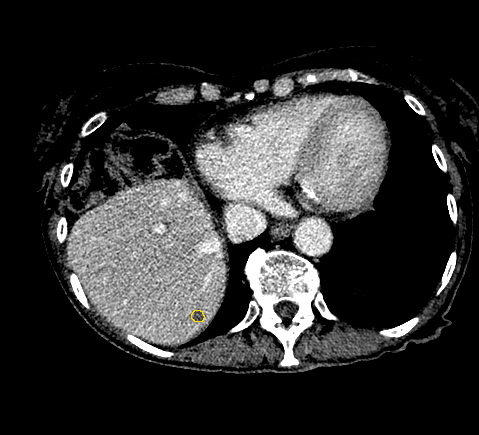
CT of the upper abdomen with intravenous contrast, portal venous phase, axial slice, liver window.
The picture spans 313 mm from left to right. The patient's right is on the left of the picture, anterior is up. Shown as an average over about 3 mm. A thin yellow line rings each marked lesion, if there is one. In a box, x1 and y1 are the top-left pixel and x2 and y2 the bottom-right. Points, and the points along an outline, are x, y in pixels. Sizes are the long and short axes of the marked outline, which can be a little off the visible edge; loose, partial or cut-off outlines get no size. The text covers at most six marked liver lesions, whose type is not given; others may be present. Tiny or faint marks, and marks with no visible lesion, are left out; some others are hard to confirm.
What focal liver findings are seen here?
Hypoattenuating lesion in the right liver lobe, posteriorly, about 8 mm.